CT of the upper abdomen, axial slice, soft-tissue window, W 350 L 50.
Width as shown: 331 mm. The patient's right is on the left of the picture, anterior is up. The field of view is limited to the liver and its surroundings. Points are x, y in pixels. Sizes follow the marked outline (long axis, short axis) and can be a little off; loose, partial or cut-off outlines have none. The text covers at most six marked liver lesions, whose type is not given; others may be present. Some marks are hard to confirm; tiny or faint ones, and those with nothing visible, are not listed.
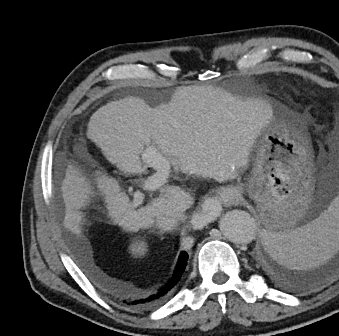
On this image: Hypoattenuating lesion in the liver. It is larger on the slices above. Position: (238, 170).
IMPRESSION: Hypoattenuating lesion in the liver.